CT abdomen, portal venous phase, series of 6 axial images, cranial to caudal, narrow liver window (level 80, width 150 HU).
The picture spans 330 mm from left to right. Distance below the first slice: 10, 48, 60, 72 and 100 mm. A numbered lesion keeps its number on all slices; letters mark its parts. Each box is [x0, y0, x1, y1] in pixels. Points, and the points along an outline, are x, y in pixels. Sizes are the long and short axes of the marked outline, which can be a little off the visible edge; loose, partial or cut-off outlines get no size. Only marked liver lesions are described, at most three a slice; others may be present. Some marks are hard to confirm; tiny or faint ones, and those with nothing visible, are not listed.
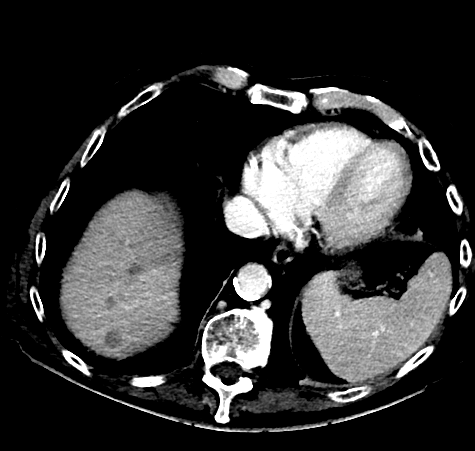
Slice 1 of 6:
This slice shows three marked liver lesions. (1) 11 x 9 mm hypoattenuating lesion in the right liver lobe, within [127, 262, 142, 276]. (2) 7 mm hypoattenuating focal lesion in the right lobe, toward the back, within [106, 297, 115, 306]. (3) Hypoattenuating lesion, in the right lobe, toward the back, at (110, 338). Lesion 2 is too small to characterize. Lesion 1 measures about 60 HU against about 90 HU in the liver around it.
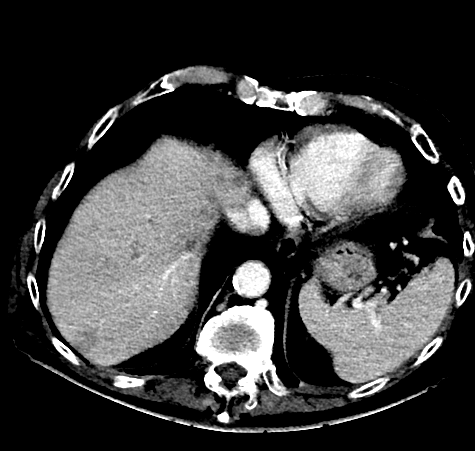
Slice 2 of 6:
At least two marked liver lesions are seen on this slice. (4) Hypoattenuating lesion, in the right liver lobe, toward the back, at (88, 335). This slice passes near its upper end. (5) 7 mm hypoattenuating focal lesion in the liver, within [186, 240, 195, 248]. At this size, lesion 5 is too small to characterize. Lesion 4's attenuation is about 80 HU; the adjacent liver is about 100 HU.
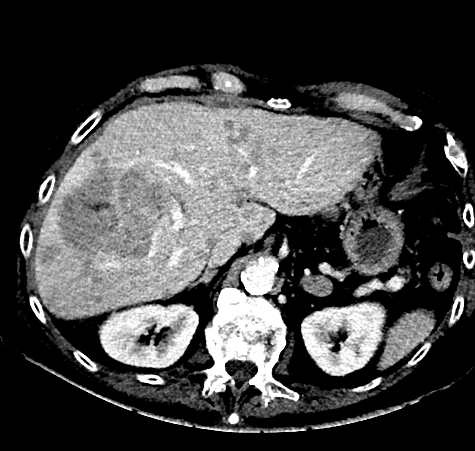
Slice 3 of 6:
This slice shows at least three marked areas, which belong to at least two liver lesions. (6a) Lobulated hypoattenuating part mostly in the right hepatic lobe, 80 x 79 mm overall, within [59, 152, 170, 257]. (6b) 14 x 10 mm oval hypoattenuating part in the right lobe, within [39, 246, 57, 262]. (7) Hypoattenuating lesion, 7 mm, in the left lobe, within [225, 121, 233, 128]. At this size, lesion 7 is too small to characterize. Part 6a's attenuation is about 85 HU; the adjacent liver is about 110 HU. Its outline is notched, as when neighboring lesions touch.
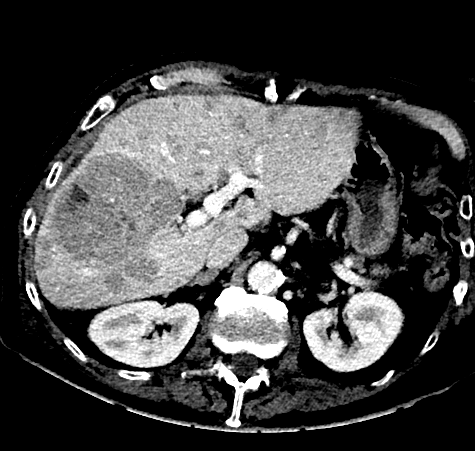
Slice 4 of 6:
(6) A lobulated hypoattenuating lesion is seen mostly in the right hepatic lobe; it measures about 96 x 91 mm overall on this slice. It measures about 85 HU against about 110 HU in the liver around it. It could be a cluster of lesions or two adjacent lesions that have merged. Its bounding box is [52, 155, 182, 291].
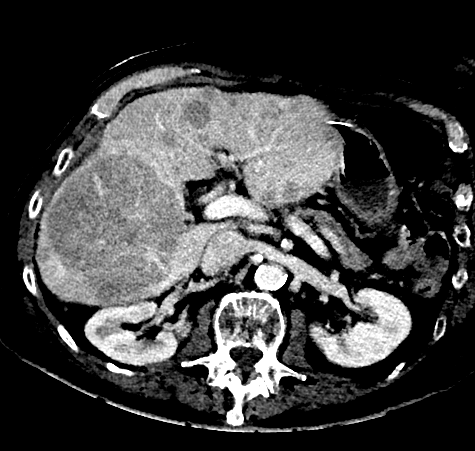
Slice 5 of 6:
This slice shows four marked areas, which belong to three liver lesions. (6) 105 x 95 mm hypoattenuating lesion mainly in the right lobe, within [45, 154, 182, 303]. (8a) 21 x 21 mm rounded hypoattenuating part in the left liver lobe, within [182, 100, 209, 128]. (8b) Hypoattenuating part, 12 x 10 mm, in the liver, within [161, 132, 176, 146]. Lesion 6 is hypoattenuating to the liver parenchyma by about 25 HU (85 versus 110 HU).
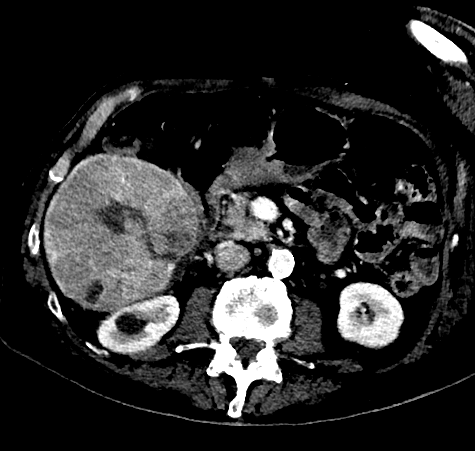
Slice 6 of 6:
(6) A rounded lesion is seen mainly in the right lobe, subcapsular; it measures about 110 x 104 mm on this slice. It shows heterogeneous contrast enhancement, from about 45 to 100 HU. Its bounding box is [50, 155, 199, 309].
IMPRESSION: More than 15 liver lesions are marked in the scan in both lobes. The largest has a longest axial diameter of 110 mm over all slices, spans 122 mm from top to bottom and holds about 600 mL.